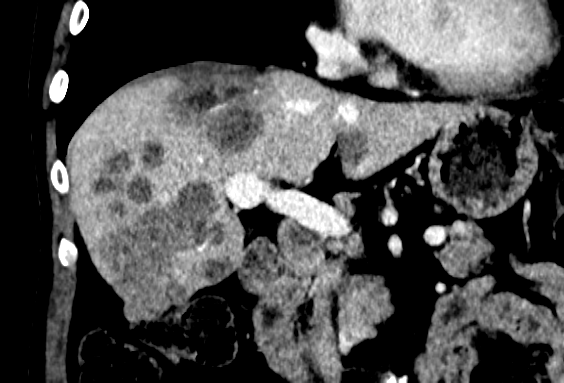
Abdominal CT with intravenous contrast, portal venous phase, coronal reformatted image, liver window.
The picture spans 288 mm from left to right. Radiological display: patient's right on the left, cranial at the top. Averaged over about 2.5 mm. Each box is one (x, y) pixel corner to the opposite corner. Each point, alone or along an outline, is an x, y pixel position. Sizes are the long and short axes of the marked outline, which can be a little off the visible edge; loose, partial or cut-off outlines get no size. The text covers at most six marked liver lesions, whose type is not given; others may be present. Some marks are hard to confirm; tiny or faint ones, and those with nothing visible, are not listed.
This plane shows four marked areas, which belong to three liver lesions. (1a) Large hypoattenuating part in the right lobe, subcapsular, at (160, 254). (2) Hypoattenuating lesion in the liver, subcapsular, at (224, 102). (3) 1.9 x 1.8 cm round hypoattenuating focal lesion in the liver, subcapsular, within (336, 131) to (369, 167). (1b) Hypoattenuating, poorly enhancing part, 1.5 x 1.1 cm, in the right lobe, within (141, 141) to (163, 167). Part 1a measures about 70 HU against about 105 HU in the liver around it. It shows heterogeneous contrast enhancement, from about 50 to 100 HU. It could be a cluster of lesions or two adjacent lesions that have merged.